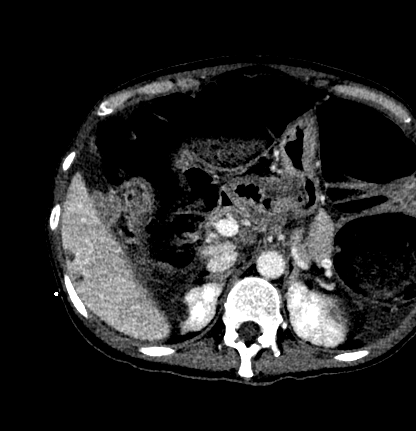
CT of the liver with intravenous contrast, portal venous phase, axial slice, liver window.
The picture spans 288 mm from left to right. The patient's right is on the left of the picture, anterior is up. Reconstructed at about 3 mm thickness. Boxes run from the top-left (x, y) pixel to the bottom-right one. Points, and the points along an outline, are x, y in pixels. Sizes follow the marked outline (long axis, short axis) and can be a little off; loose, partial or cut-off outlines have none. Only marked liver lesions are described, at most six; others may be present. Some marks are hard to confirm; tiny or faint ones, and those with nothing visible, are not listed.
- Findings: Two marked liver lesions are seen on this slice. (1) Hypoattenuating lesion, 6 mm, in the right liver lobe, outline 69,252 74,254 74,258 72,260 67,258 67,254. (2) 4 mm hypoattenuating lesion in the right lobe, posteriorly, within (78, 276) to (82, 280). At this size, both are too small to characterize.
- Impression: Multiple liver lesions in the right lobe, up to 6 mm here.